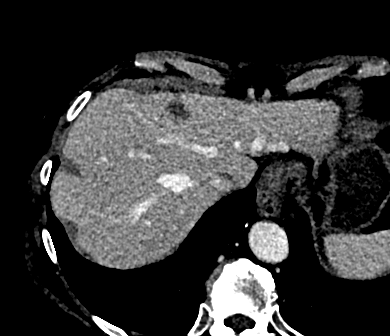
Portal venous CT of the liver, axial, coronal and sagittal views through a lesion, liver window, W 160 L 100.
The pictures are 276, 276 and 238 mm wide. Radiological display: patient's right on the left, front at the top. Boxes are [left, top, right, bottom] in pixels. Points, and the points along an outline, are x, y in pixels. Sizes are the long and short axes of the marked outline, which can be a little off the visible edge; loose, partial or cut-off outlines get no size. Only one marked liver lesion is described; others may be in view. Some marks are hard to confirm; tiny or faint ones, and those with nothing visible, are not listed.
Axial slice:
A round poorly enhancing, hypoattenuating focal lesion is seen in the liver; it measures about 1.8 x 1.5 cm on this slice. It measures about 60 HU against about 105 HU in the liver around it. Position: [166, 100, 189, 122].
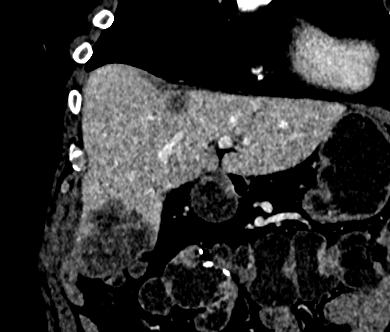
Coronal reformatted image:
1.7 x 1.4 cm. Position: [167, 93, 188, 114].
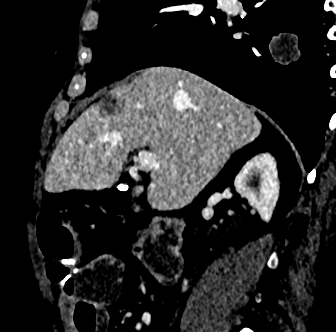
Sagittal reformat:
1.8 x 1.7 cm. Position: [100, 93, 122, 114].
Summary: The lesion is 1.7 x 1.6 x 1.5 cm in extent (transverse x anteroposterior x craniocaudal), about 2 mL.